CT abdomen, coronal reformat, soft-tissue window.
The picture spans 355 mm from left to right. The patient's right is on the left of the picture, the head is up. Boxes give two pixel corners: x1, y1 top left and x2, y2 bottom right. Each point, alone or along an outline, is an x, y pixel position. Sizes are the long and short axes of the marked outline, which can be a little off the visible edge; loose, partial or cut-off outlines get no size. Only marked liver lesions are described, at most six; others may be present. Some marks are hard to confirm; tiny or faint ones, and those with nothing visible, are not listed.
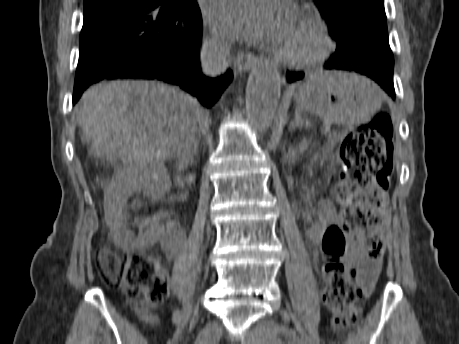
Findings: A rounded lesion is seen in the right hepatic lobe; it measures about 4.9 x 4.3 cm on this plane. Its outline runs through 147,93 157,93 158,96 170,98 171,101 181,103 183,106 188,119 188,128 181,139 176,141 175,144 160,146 159,149 147,149 146,146 140,146 134,139 127,123 128,109 134,98 146,96.
Summary: Rounded lesion, 4.9 cm, in the right hepatic lobe.